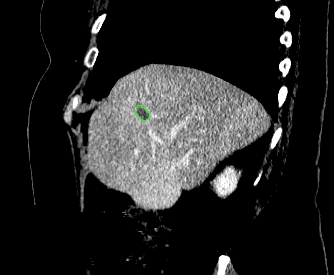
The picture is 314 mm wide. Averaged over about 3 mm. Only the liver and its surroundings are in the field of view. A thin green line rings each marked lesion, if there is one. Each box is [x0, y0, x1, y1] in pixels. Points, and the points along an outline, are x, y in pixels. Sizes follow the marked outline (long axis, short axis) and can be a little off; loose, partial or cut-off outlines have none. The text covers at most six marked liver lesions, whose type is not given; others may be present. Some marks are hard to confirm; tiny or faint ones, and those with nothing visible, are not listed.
Portal venous liver CT, sagittal reconstruction, liver window.
There is an oval hypoattenuating focal lesion in the right hepatic lobe, measuring about 1.4 x 0.9 cm. Its attenuation is about 40 HU; the adjacent liver is about 95 HU. It is well circumscribed.